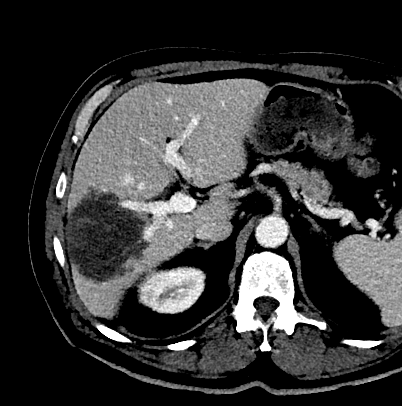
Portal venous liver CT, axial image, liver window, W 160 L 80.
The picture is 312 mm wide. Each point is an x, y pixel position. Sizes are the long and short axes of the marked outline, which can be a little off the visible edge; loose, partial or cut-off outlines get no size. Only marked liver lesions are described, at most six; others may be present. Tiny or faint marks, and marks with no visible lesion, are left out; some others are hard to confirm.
Findings: There is a rounded hypoattenuating lesion in the right hepatic lobe, measuring about 72 by 65 mm. Its attenuation is about 25 HU; the adjacent liver is about 90 HU.
Impression: Rounded hypoattenuating lesion in the right hepatic lobe, up to 7.2 cm here.